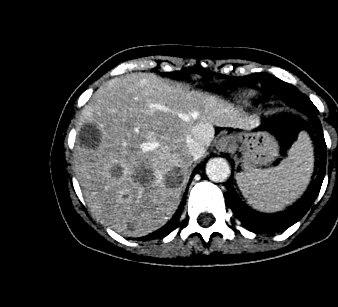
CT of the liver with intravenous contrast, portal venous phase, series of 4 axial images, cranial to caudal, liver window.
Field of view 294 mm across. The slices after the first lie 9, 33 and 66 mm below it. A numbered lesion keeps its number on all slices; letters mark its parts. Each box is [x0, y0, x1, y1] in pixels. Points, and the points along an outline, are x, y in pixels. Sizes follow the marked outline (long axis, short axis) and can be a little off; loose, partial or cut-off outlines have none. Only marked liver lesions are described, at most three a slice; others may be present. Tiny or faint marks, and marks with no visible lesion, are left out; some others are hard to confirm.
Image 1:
There are five marked areas on this slice; they are parts of four liver lesions. (1) Round poorly enhancing, hypoattenuating lesion, 24 by 23 mm, in the right liver lobe, within [76, 123, 101, 148]. (2a) Rounded poorly enhancing, hypoattenuating part, 21 by 19 mm, in the liver, within [163, 167, 184, 188]. (2b) 20 by 19 mm rounded poorly enhancing, hypoattenuating part in the right liver lobe, within [132, 166, 154, 187]. Lesion 1 is hypoattenuating to the liver parenchyma by about 50 HU (35 versus 85 HU).
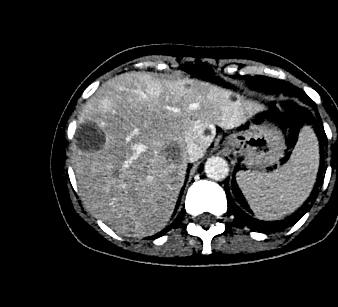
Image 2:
This slice shows at least five marked liver lesions. (1) 29 by 26 mm round hypoattenuating lesion in the right hepatic lobe, within [74, 121, 105, 151]. (2) Lobulated hypoattenuating mass lesion in the liver, at (173, 153). (3) 9 mm hypoattenuating lesion in the right lobe, within [112, 167, 120, 177]. Lesion 1 measures about 30 HU against about 85 HU in the liver around it. It is well circumscribed.
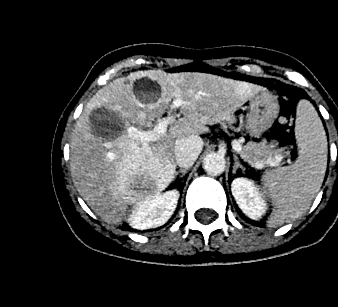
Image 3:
Three focal liver lesions are marked on this slice. (2) Lesion with heterogeneous enhancement, mainly in the right lobe, at (146, 175). (4) 34 by 27 mm poorly enhancing, hypoattenuating mass in the right liver lobe, within [89, 107, 125, 140]. (5) Rounded hypoattenuating focal lesion, 26 by 22 mm, in the liver, within [133, 77, 160, 103]. Lesion 2's values run from about 80 to 145 HU.
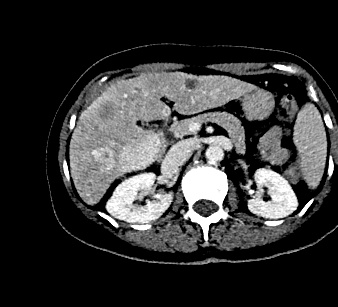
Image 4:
Four marked liver lesions are seen on this slice. (2) Hyperattenuating lesion, mostly in the right hepatic lobe, at (146, 151). (6) Almost isoattenuating lesion, in the right hepatic lobe, at (105, 156). (7) Hypoattenuating focal lesion, 10 by 10 mm, in the left lobe, within [186, 78, 196, 88]. Lesion 2 measures about 130 HU against about 100 HU in the liver around it.
Summary: More than 15 liver lesions are marked in the scan in both lobes.